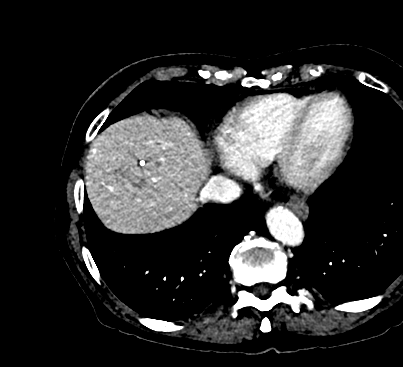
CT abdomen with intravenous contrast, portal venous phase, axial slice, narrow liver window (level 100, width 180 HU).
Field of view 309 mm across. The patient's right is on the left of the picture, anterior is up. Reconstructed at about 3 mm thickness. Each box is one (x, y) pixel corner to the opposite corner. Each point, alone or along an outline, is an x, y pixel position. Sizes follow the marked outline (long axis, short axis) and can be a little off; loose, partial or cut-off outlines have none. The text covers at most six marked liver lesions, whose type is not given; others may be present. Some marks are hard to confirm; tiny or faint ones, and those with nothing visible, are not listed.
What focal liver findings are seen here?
There is a mildly hypoattenuating lesion in the right hepatic lobe.
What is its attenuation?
Its attenuation is about 105 HU; the adjacent liver is about 120 HU.
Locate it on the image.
It lies at (138, 180).